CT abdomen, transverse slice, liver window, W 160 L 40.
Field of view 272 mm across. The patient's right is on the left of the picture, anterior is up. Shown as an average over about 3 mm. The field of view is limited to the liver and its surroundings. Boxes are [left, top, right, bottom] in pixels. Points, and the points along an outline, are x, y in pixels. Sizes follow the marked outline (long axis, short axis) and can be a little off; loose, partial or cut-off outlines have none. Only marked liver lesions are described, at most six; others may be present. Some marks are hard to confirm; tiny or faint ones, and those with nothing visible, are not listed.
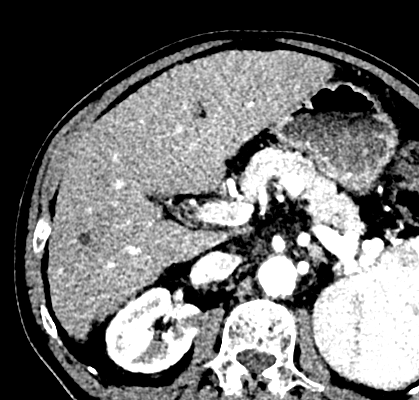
Findings: This slice shows a hypoattenuating focal lesion in the right liver lobe, about 0.8 cm. At this size it is too small to characterize. Location on the image: [78, 233, 90, 244].
Summary: Hypoattenuating focal lesion in the right liver lobe, 8 mm on this slice.